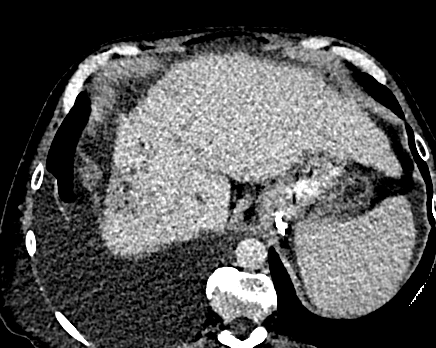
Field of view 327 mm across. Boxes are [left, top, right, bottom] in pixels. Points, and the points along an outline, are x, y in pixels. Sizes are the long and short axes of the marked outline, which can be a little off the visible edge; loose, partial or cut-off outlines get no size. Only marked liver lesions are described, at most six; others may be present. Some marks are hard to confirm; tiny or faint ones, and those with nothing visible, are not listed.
CT of the liver, axial slice, liver window.
A heterogeneous lesion is seen mainly in the right lobe. Its attenuation is heterogeneous, from about 40 to 110 HU. It lies at (127, 183).